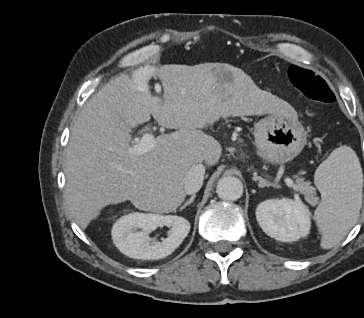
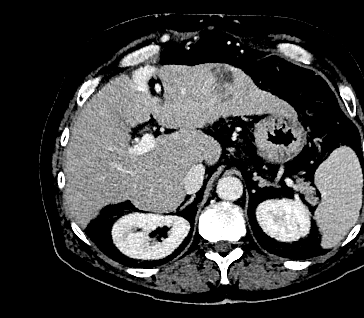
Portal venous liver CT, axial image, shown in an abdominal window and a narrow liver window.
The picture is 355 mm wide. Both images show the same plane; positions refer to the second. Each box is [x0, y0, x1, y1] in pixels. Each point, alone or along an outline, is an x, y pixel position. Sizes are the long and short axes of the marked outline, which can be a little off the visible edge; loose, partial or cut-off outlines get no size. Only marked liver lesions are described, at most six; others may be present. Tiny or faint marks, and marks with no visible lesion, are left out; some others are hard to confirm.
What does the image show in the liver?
Hypoattenuating mass lesion in the left liver lobe, about 36 by 20 mm.
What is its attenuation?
Its attenuation is about 55 HU; the adjacent liver is about 85 HU.
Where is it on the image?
Location on the image: [211, 65, 233, 100].